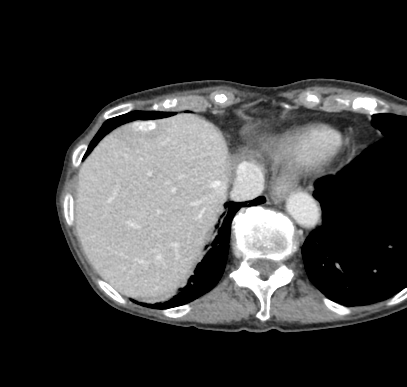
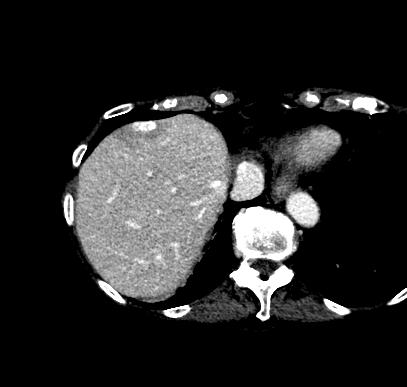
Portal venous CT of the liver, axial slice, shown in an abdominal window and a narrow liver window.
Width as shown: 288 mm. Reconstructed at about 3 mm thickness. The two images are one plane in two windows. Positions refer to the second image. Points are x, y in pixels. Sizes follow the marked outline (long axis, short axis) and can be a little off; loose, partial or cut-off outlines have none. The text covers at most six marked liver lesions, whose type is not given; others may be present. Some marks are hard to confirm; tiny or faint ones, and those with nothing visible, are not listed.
Hyperattenuating focal lesion in the right hepatic lobe, toward the front, about 1.6 x 0.9 cm. It is hyperattenuating to the liver parenchyma by about 70 HU (195 versus 125 HU).